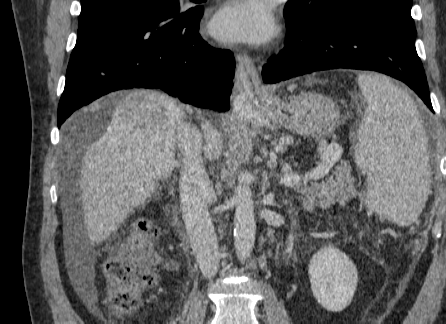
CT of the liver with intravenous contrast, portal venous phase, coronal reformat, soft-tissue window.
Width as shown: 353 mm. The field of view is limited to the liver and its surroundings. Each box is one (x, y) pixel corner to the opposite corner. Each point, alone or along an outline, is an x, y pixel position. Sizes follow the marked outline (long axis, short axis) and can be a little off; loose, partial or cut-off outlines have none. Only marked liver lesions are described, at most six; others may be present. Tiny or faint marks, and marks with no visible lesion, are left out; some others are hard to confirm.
{"findings": "Ovoid hypoattenuating mass mostly in the right hepatic lobe, about 4.3 x 3.2 cm.", "appearance": "It measures about 70 HU against about 90 HU in the liver around it.", "position": "Its bounding box is (117, 94) to (169, 133).", "impression": "Ovoid hypoattenuating mass, 4.3 cm, mostly in the right hepatic lobe."}